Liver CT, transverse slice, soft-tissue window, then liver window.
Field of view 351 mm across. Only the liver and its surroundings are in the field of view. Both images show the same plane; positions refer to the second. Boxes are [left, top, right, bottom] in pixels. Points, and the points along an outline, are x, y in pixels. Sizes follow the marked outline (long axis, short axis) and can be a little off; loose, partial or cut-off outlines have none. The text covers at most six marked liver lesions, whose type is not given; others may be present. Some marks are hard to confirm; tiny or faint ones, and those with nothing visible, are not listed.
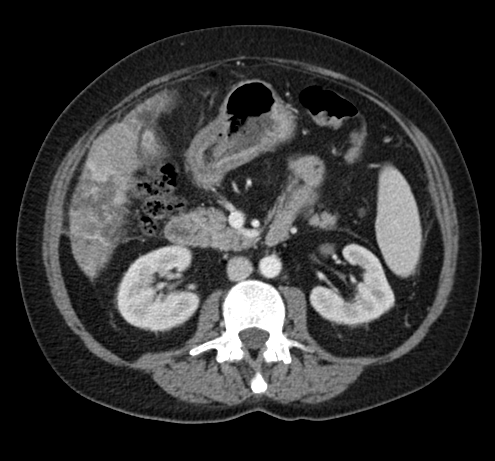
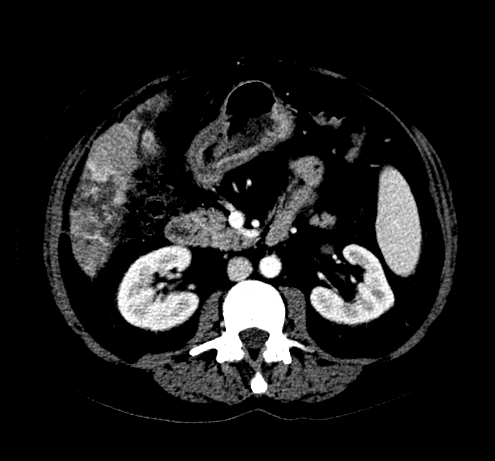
Description: There is a lesion in the right liver lobe. It is larger on the slices above. It is heterogeneous, ranging from about 20 to 90 HU. Position: (100, 209).
Impression: Lesion in the right liver lobe.